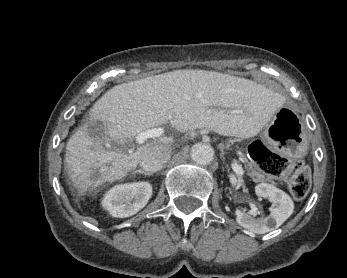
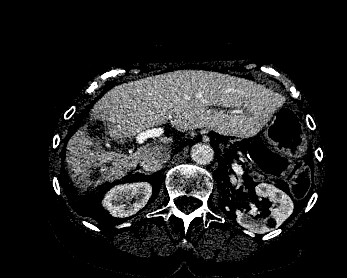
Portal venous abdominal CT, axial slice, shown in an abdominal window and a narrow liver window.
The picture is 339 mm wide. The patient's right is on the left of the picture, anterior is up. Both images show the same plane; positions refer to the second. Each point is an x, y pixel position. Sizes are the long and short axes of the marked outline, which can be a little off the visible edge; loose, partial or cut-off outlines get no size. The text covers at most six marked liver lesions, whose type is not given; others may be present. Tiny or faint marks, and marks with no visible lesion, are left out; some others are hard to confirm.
Findings: This slice shows two marked liver lesions. (1) Hypoattenuating, poorly enhancing lesion, in the right lobe, at (97, 129). This slice passes near its lower end. (2) Rounded hypoattenuating, poorly enhancing focal lesion, 1.3 x 1.2 cm, in the right hepatic lobe, at (95, 174). Lesion 1 is hypoattenuating to the liver parenchyma by about 55 HU (45 versus 100 HU).
Conclusion: Multiple liver lesions in the right lobe.